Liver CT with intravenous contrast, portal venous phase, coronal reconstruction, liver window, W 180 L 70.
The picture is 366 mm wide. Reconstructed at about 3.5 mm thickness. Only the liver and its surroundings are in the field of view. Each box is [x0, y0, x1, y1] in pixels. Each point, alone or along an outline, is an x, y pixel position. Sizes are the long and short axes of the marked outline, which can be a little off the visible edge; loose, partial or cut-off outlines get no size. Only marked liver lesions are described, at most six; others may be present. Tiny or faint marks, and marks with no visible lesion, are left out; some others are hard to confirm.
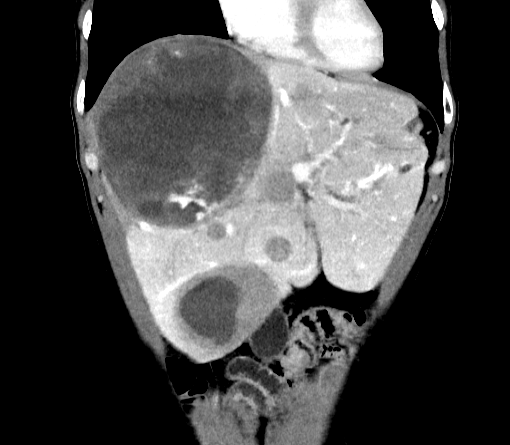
Description: At least eight marked liver lesions are seen on this plane. (1) Large poorly enhancing, hypoattenuating lesion, in the liver, abutting the liver capsule, at (185, 125). (2) 74 by 53 mm oval hypoattenuating lesion in the liver, outline 230,264 254,264 266,271 274,281 276,299 267,313 256,324 240,329 235,334 235,338 228,343 215,345 205,339 198,338 181,325 177,314 178,301 183,287 187,282 198,276 207,276 219,268 229,266. (3) Hypoattenuating lesion, 28 by 27 mm, mostly in the left hepatic lobe, outline 278,167 288,168 292,173 296,183 296,192 294,198 291,202 288,203 272,203 264,198 261,191 261,182 264,177. (4) 20 by 19 mm hypoattenuating lesion in the liver, outline 273,237 284,238 290,245 289,255 282,261 271,260 265,251 265,244 267,240. (5) Hypoattenuating lesion, in the left liver lobe, at (304, 91). (6) Rounded hypoattenuating lesion, 14 by 14 mm, in the liver, outline 214,222 219,222 224,225 225,236 221,239 213,239 207,232 209,225. Lesion 1 is hypoattenuating to the liver parenchyma by about 70 HU (40 versus 110 HU).
IMPRESSION: Multiple liver lesions. All are hypoattenuating to the liver.